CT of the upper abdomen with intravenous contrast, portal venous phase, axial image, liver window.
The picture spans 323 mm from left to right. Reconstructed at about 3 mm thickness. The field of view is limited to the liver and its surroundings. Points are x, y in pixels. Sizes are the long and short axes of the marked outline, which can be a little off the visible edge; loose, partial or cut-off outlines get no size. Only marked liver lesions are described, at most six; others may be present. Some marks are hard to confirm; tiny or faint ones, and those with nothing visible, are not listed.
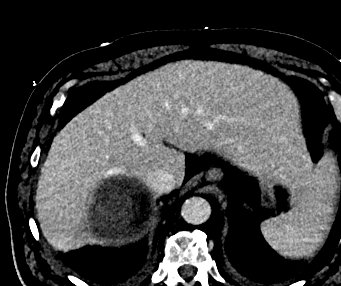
There is a rounded hypoattenuating lesion mostly in the right hepatic lobe, measuring about 75 by 66 mm. It is hypoattenuating to the liver parenchyma by about 60 HU (30 versus 90 HU).